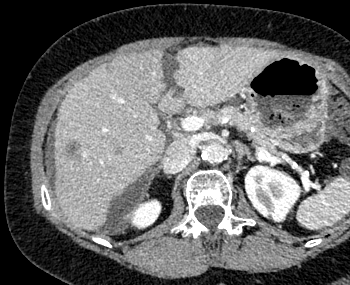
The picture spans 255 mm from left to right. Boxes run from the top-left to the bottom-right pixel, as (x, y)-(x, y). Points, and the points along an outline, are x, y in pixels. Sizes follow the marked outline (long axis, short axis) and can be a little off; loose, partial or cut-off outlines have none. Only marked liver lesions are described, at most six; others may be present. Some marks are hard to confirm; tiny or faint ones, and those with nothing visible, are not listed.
Portal venous liver CT, axial slice, soft-tissue window, W 350 L 50.
Description: Two marked liver lesions are seen on this slice. (1) 1.5 x 1.3 cm round hypoattenuating focal lesion in the right liver lobe, outline (70, 141) (76, 141) (80, 145) (81, 155) (77, 160) (69, 159) (64, 153) (64, 148). (2) 0.6 cm hypoattenuating focal lesion in the right hepatic lobe, within (115, 147)-(122, 153). At this size, lesion 2 is too small to characterize. Lesion 1 is hypoattenuating to the liver parenchyma by about 50 HU (70 versus 120 HU).
Summary: Two liver lesions in the right lobe, the largest 1.5 cm on this slice.